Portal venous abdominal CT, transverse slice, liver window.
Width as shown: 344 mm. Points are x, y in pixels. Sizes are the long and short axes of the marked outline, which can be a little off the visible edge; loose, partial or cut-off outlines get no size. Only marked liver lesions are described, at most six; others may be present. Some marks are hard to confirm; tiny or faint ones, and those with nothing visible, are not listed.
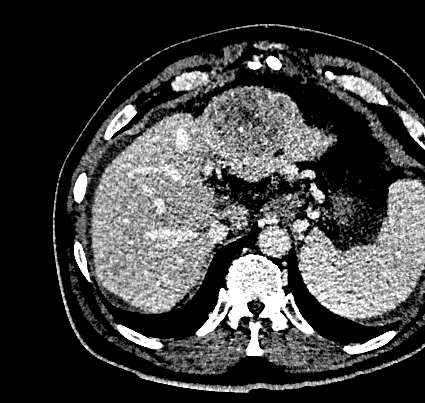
This slice shows a hypoattenuating mass lesion in the left hepatic lobe, subcapsular, about 71 by 58 mm. It measures about 75 HU against about 105 HU in the liver around it. It is partially enhancing, ranging from about 35 to 110 HU.